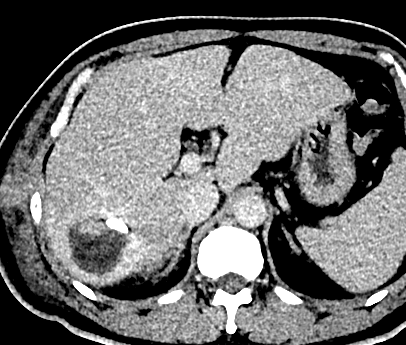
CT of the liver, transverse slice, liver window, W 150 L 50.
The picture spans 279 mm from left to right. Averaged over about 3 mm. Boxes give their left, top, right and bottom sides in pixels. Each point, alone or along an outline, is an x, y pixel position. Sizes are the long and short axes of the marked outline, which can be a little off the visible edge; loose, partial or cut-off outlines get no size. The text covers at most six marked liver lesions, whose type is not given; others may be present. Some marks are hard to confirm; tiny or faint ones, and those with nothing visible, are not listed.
A rounded hypoattenuating lesion is seen in the right lobe, toward the back; it measures about 4.1 x 3.8 cm on this slice. Its attenuation is about 20 HU; the adjacent liver is about 85 HU. It is heterogeneous, ranging from about 0 to 75 HU. It contains markedly hyperattenuating material (over 500 HU) at (108, 225). Its outline runs through (87, 221) (106, 224) (118, 229) (123, 233) (125, 238) (125, 244) (120, 259) (111, 270) (103, 274) (97, 274) (83, 270) (78, 266) (72, 256) (69, 230) (73, 225).